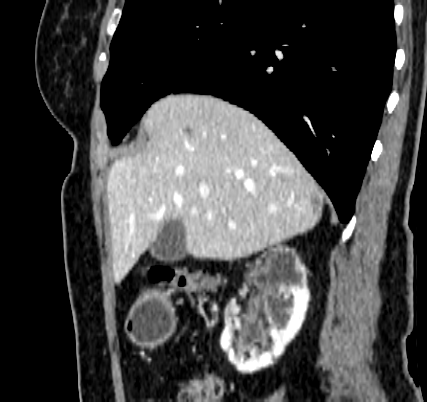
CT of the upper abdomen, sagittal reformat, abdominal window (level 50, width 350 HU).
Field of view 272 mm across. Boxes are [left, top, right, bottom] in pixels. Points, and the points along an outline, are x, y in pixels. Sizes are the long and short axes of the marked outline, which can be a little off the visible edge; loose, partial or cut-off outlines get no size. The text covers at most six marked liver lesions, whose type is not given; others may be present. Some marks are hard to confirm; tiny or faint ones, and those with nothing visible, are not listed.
FINDINGS: This plane shows two marked liver lesions. (1) Hypoattenuating lesion, in the right hepatic lobe, posteriorly, subcapsular, at (317, 207). (2) 0.5 cm hypoattenuating lesion in the liver, within [185, 129, 191, 134]. Lesion 2 is too small to characterize. Lesion 1's attenuation is about 80 HU; the adjacent liver is about 125 HU.
IMPRESSION: Multiple liver lesions.